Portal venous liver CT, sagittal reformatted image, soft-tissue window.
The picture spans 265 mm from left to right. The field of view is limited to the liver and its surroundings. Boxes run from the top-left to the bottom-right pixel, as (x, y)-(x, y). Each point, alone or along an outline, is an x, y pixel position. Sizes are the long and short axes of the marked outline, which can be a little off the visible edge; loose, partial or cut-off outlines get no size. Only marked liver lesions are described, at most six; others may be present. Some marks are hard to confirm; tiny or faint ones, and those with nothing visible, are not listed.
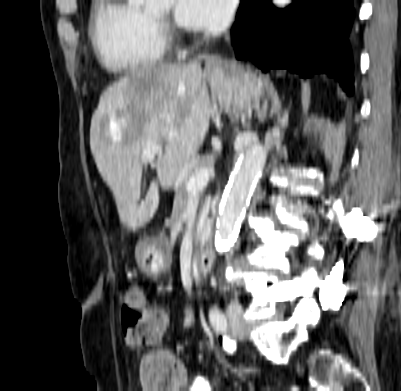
{"findings": "This plane shows a large lobulated heterogeneously enhancing lesion in the left lobe.", "appearance": "Its values run from about 70 to 170 HU. It could be a cluster of lesions or two adjacent lesions that have merged.", "position": "(147, 92).", "impression": "Large lobulated heterogeneously enhancing lesion in the left lobe on this plane."}